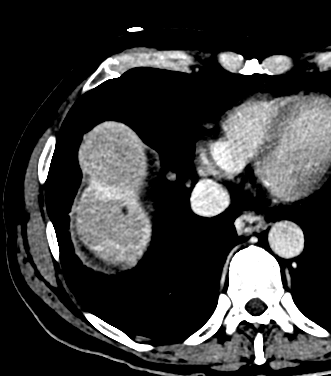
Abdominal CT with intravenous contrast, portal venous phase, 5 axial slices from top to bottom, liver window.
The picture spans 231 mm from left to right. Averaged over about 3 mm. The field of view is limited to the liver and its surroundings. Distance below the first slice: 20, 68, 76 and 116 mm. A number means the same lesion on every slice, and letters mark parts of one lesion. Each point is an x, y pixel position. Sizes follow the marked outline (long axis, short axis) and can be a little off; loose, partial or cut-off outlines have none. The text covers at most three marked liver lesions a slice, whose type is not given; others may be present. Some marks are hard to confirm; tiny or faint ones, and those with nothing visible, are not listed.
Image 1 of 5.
One marked liver lesion appears as two separate parts on this slice. (1a) 60 by 45 mm nearly isoattenuating part in the right liver lobe, abutting the liver capsule, at (117, 234). (1b) Almost isoattenuating part in the right liver lobe, abutting the liver capsule, at (114, 159). Part 1a measures about 95 HU against about 100 HU in the liver around it.
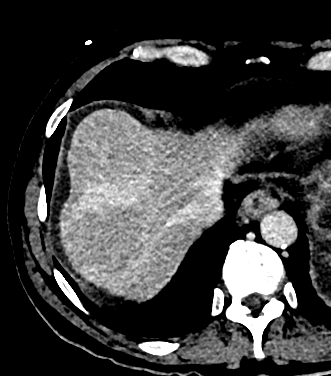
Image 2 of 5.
(1) This slice shows a mass lesion with heterogeneous enhancement in the right lobe, about 60 by 47 mm. Location on the image: (115, 240).
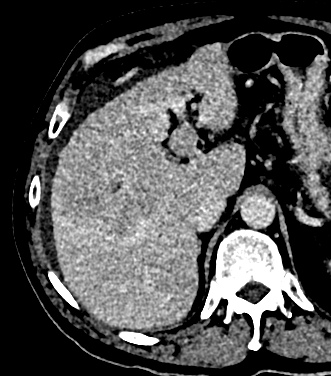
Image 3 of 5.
(1) A large lobulated mildly hypoattenuating mass lesion is seen in the right hepatic lobe. It is larger on the slices above. It measures about 90 HU against about 105 HU in the liver around it. It could be a cluster of lesions or two adjacent lesions that have merged. Position: (85, 200).
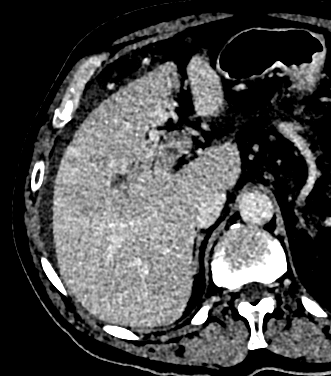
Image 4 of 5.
This slice shows two marked areas that join into one lesion outside it. (1a) Part in the right lobe, at (126, 202). This slice passes near its lower end. (1b) Faintly hypoattenuating part, in the right lobe, at (85, 207). This slice passes near its lower end.
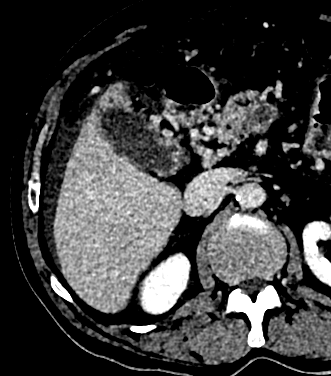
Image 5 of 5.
No marked lesion here. Liver attenuation is about 105 HU.
IMPRESSION: Marked liver lesions in the right lobe; areas that are separate on one slice join above or below it.